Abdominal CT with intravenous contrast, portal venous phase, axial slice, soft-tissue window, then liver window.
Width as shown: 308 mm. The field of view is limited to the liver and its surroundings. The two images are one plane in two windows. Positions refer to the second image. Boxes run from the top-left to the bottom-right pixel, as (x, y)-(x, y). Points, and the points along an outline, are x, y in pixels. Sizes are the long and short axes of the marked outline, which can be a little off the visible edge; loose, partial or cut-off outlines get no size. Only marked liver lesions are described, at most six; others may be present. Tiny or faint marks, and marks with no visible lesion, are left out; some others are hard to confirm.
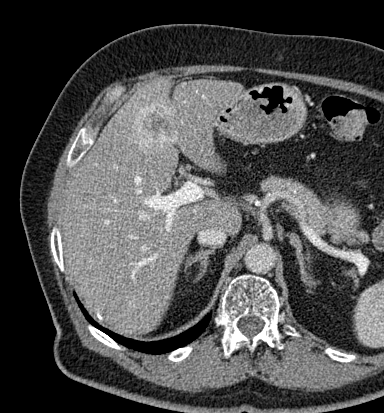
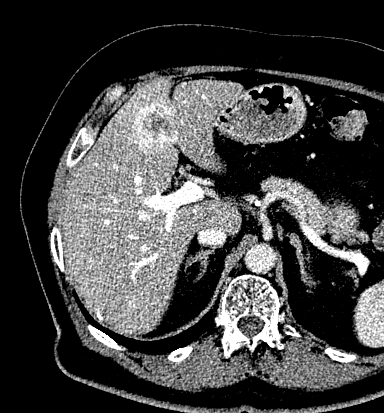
On this image: There is a round mass lesion with heterogeneous enhancement in the liver, measuring about 35 by 30 mm. It ranges from about 50 to 150 HU. Its edge follows (151, 107) (160, 107) (164, 109) (171, 122) (172, 137) (169, 142) (164, 146) (157, 145) (144, 147) (135, 138) (135, 135) (139, 130) (138, 127) (139, 117).
IMPRESSION: Round mass lesion with heterogeneous enhancement in the liver, up to 3.5 cm here.